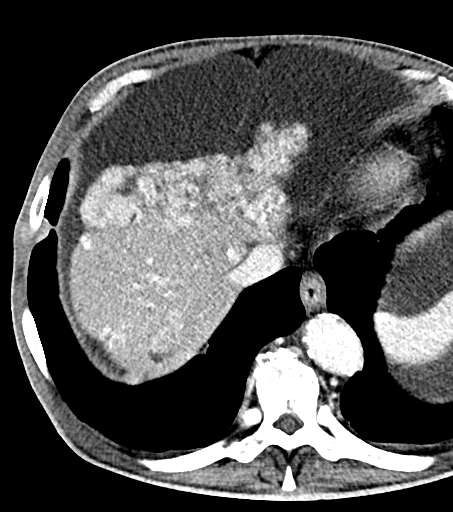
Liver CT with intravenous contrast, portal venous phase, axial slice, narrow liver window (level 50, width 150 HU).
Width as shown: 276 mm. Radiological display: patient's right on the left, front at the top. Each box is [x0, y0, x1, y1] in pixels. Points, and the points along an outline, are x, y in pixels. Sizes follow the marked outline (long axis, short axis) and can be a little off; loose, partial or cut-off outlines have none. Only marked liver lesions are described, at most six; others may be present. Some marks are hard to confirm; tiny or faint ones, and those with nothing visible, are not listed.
{"findings": "At least two marked liver lesions are seen on this slice. (1) Large heterogeneously enhancing lesion, in the liver, at (241, 184). (2) Hypoattenuating lesion, in the right hepatic lobe, posteriorly, at (156, 357).", "appearance": "Lesion 1 ranges from about 45 to 105 HU. It could be a cluster of lesions or two adjacent lesions that have merged.", "impression": "Multiple liver lesions in both lobes."}